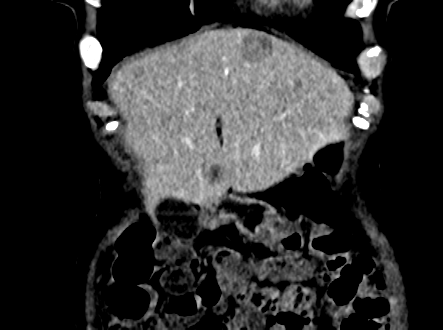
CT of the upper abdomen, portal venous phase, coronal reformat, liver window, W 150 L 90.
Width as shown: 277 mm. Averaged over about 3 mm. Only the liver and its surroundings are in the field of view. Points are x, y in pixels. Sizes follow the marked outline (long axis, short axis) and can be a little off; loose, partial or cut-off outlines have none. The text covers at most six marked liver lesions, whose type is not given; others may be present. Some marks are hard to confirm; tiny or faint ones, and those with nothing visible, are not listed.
At least two marked liver lesions are seen on this plane. (1) 2.1 x 2.0 cm round hypoattenuating focal lesion in the left liver lobe, at (255, 47). (2) Hypoattenuating, poorly enhancing lesion in the left liver lobe, at (215, 174). Lesion 1's attenuation is about 85 HU; the adjacent liver is about 105 HU.